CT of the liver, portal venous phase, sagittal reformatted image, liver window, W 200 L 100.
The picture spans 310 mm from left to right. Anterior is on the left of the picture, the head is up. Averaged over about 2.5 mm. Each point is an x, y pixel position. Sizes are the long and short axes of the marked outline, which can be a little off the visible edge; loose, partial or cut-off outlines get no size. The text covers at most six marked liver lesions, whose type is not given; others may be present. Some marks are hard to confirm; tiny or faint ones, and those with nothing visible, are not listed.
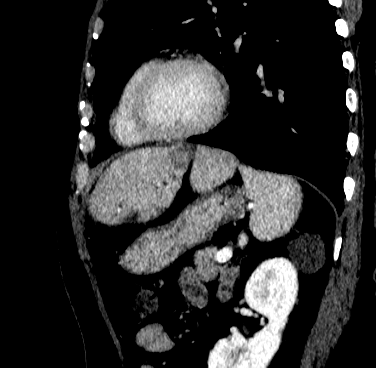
Description: This plane shows a round hypoattenuating focal lesion in the left hepatic lobe, about 2.3 x 1.9 cm. It measures about 85 HU against about 110 HU in the liver around it.
Conclusion: Round hypoattenuating focal lesion, 2.3 cm, in the left hepatic lobe.